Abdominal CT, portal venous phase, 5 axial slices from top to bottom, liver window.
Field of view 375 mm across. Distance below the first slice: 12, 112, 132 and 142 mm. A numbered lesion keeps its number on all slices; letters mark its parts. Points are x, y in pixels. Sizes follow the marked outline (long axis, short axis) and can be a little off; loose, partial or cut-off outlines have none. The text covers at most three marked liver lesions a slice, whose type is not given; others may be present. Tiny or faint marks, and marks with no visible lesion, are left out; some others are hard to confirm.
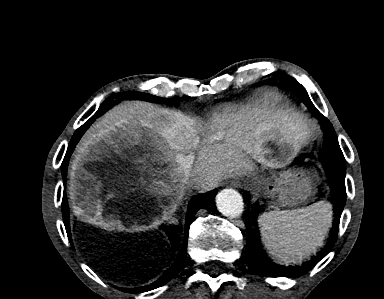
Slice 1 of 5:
This slice shows two marked liver lesions. (1) 128 x 103 mm hypoattenuating mass lesion mostly in the right hepatic lobe, at (130, 178). (2) Hypoattenuating mass, 36 x 28 mm, in the left liver lobe, at (276, 148). Lesion 1 is hypoattenuating to the liver parenchyma by about 45 HU (50 versus 95 HU). It is partially enhancing, ranging from about 15 to 85 HU.
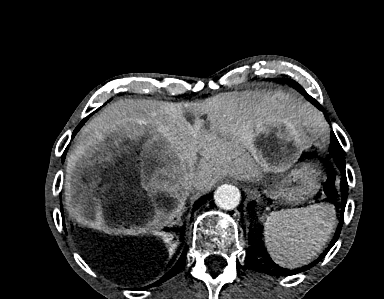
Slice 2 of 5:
At least three marked liver lesions are seen on this slice. (1) 116 x 106 mm rounded hypoattenuating lesion mostly in the right hepatic lobe, at (131, 180). (2) 46 x 37 mm poorly enhancing, hypoattenuating mass in the left liver lobe, at (274, 143). (3) Hypoattenuating lesion, in the left lobe, at (194, 116). Lesion 1 is hypoattenuating to the liver parenchyma by about 40 HU (55 versus 95 HU). It enhances only in part, measuring from about 20 to 90 HU.
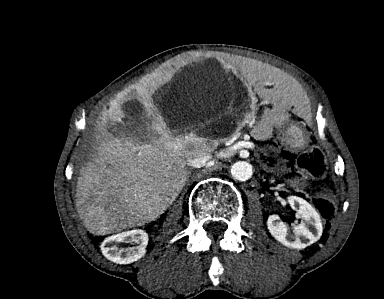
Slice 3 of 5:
This slice shows at least two marked liver lesions. (4) Hypoattenuating lesion, 100 x 80 mm, mostly in the left hepatic lobe, at (197, 94). (5) 55 x 50 mm hypoattenuating mass mostly in the right hepatic lobe, at (134, 125). Lesion 4's attenuation is about 40 HU; the adjacent liver is about 95 HU. It enhances only in part, measuring from about 30 to 90 HU.
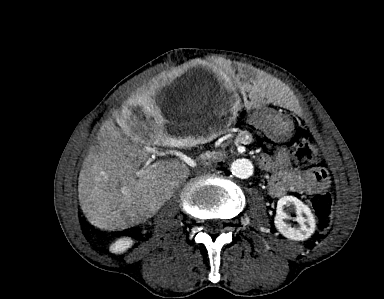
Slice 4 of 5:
This slice shows at least two marked liver lesions. (4) Large poorly enhancing, hypoattenuating lesion mostly in the left hepatic lobe, at (196, 103). (5) Hypoattenuating mass, in the liver, at (142, 125). Lesion 4 is hypoattenuating to the liver parenchyma by about 50 HU (45 versus 95 HU).
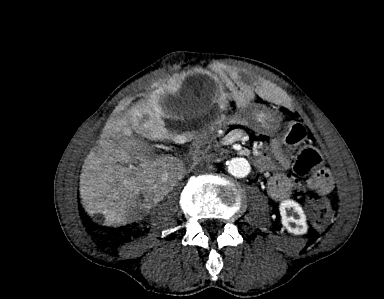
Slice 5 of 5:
Five focal liver lesions are marked on this slice. (4) Rounded hypoattenuating, poorly enhancing lesion, 67 x 58 mm, mainly in the left lobe, at (191, 105). (6) Hypoattenuating focal lesion, in the right liver lobe, at (138, 207). (7) Oval hypoattenuating focal lesion, 16 x 9 mm, in the left liver lobe, at (248, 80). Lesion 4 measures about 50 HU against about 90 HU in the liver around it.
IMPRESSION: Eight marked liver lesions are seen on these slices in both lobes. The largest has a longest axial diameter of 131 mm over all slices, spans 108 mm from top to bottom and holds about 680 mL.